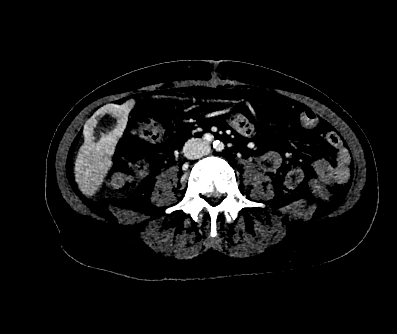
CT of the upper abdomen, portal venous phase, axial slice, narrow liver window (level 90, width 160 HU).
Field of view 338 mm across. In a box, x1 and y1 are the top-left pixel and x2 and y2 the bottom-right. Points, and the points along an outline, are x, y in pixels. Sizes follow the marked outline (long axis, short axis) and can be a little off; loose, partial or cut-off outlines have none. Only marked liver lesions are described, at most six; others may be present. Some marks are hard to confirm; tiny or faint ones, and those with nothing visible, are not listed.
Findings: There is a faintly hypoattenuating mass lesion in the right hepatic lobe, toward the front, abutting the liver capsule. It is hypoattenuating to the liver parenchyma by about 15 HU (90 versus 105 HU). It enhances only in part, measuring from about 15 to 125 HU. Location on the image: (107, 127).
Summary: Faintly hypoattenuating mass lesion in the right hepatic lobe on this slice.